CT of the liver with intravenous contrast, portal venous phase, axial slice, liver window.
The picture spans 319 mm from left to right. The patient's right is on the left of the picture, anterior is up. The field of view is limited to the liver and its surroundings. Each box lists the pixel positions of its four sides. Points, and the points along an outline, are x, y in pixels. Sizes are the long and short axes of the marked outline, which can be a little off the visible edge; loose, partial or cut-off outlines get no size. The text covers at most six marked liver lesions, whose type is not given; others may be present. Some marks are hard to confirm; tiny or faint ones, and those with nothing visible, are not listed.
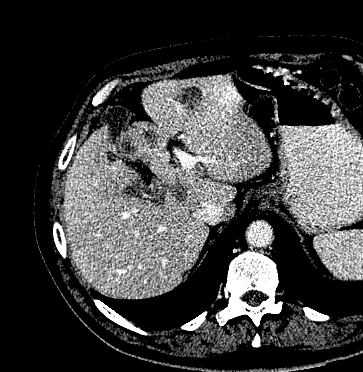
- Findings: There are six marked areas on this slice; they are parts of two liver lesions. (1a) Poorly enhancing, hypoattenuating part in the right liver lobe, at (126, 149). It is larger on the slices above. (2) Hypoattenuating, poorly enhancing focal lesion, 23 x 19 mm, mainly in the left lobe, outline (191, 86) (198, 88) (201, 93) (201, 99) (198, 105) (192, 108) (181, 104) (176, 98) (183, 89). (1b) Hypoattenuating, poorly enhancing part, in the liver, at (179, 191). This slice passes near its lower end. (1c) Poorly enhancing, hypoattenuating part, in the right lobe, at (136, 188). It is larger on the slices above. (1d) Hypoattenuating, poorly enhancing part in the right hepatic lobe, at (150, 137). This slice passes near its lower end. (1e) Hypoattenuating part in the right lobe, at (157, 194). It is larger on the slices above.
- Appearance: Part 1a measures about 55 HU against about 90 HU in the liver around it. It may consist of adjoining lesions.
- Impression: Multiple liver lesions in both lobes. All are hypoattenuating to the liver.